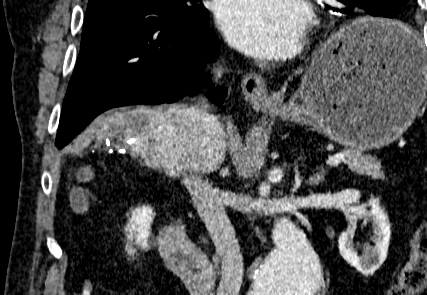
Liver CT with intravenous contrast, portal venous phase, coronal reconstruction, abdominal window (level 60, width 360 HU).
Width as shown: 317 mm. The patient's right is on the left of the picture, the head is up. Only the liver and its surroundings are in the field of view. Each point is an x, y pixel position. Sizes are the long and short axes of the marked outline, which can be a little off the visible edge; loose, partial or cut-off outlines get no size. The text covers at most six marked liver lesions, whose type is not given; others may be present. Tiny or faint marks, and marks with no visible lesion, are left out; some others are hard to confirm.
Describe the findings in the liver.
A hypoattenuating lesion is seen in the liver; it measures about 25 by 21 mm on this plane.
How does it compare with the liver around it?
It measures about 60 HU against about 110 HU in the liver around it. It enhances only in part, measuring from about 30 to 100 HU.